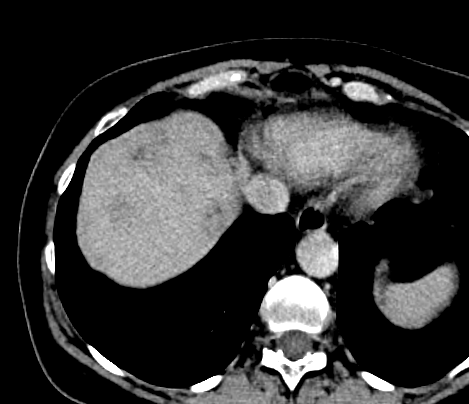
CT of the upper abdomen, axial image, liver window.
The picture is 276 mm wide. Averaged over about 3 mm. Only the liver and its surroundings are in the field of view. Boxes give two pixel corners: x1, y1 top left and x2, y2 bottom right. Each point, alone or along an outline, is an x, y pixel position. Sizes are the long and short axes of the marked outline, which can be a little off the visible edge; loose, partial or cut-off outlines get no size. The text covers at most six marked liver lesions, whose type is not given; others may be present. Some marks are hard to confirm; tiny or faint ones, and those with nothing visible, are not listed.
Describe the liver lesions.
Four marked liver lesions are seen on this slice. (1) Mildly hypoattenuating lesion mainly in the right lobe, subcapsular, at (147, 145). It is larger on the slices below. (2) Hypoattenuating lesion in the liver, subcapsular, at (215, 220). (3) Rounded slightly hypoattenuating lesion, 1.4 x 1.4 cm, in the right hepatic lobe, within x1=109 y1=197 x2=131 y2=220. (4) Hypoattenuating focal lesion in the liver, at (205, 157). This slice passes near its upper end.
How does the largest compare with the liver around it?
Lesion 1's attenuation is about 60 HU; the adjacent liver is about 75 HU.